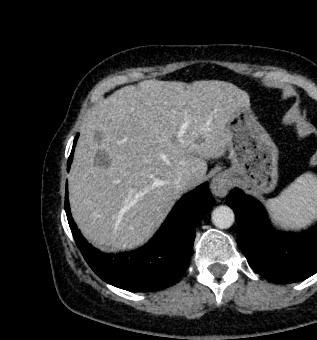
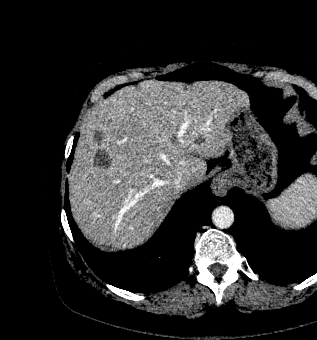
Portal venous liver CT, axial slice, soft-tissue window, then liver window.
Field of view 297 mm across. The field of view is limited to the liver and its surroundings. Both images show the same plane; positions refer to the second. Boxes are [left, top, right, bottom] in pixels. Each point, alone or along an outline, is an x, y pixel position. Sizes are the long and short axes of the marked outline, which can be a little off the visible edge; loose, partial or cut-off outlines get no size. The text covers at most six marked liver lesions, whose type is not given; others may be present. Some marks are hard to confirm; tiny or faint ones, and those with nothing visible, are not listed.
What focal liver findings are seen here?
This slice shows five marked liver lesions. (1) 19 x 17 mm poorly enhancing, hypoattenuating lesion in the right liver lobe, within [94, 150, 110, 168]. (2) 10 x 8 mm poorly enhancing, hypoattenuating lesion in the left lobe, within [195, 137, 204, 144]. (3) 8 mm hypoattenuating lesion in the right hepatic lobe, within [94, 132, 101, 140]. (4) 6 mm hypoattenuating focal lesion in the left liver lobe, within [181, 85, 186, 90]. (5) Hypoattenuating lesion in the liver, at (137, 87). Lesions 3 and 4 are too small to characterize.
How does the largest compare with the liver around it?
Lesion 1 measures about 40 HU against about 95 HU in the liver around it.